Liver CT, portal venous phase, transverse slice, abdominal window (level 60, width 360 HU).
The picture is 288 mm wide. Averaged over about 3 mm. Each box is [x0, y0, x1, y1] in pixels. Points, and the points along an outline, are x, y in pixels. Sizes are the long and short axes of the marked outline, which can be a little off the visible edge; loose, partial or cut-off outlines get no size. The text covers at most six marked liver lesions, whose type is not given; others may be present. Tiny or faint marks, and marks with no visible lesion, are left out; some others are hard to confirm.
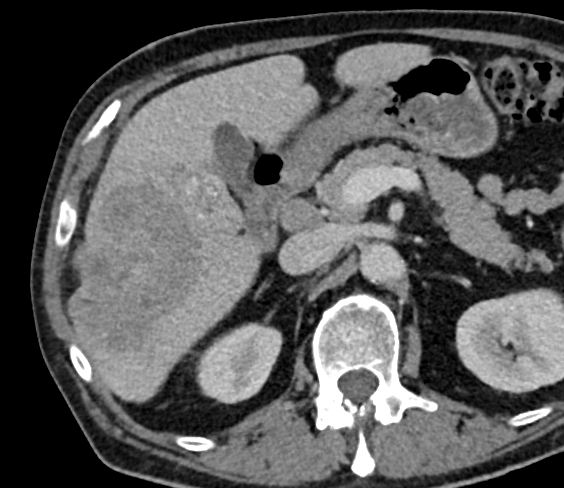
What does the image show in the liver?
A hypoattenuating lesion is seen in the right lobe; it measures about 108 x 64 mm on this slice.
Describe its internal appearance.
It is hypoattenuating to the liver parenchyma by about 25 HU (75 versus 100 HU).
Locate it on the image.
It lies within [71, 164, 232, 352].